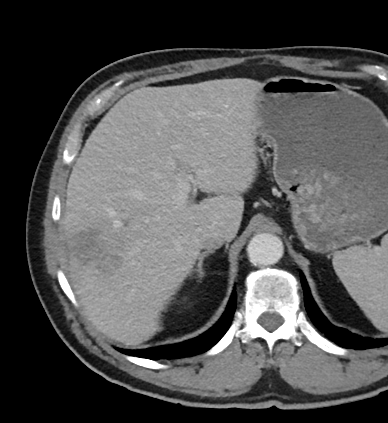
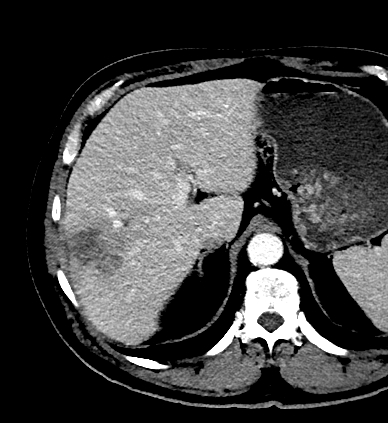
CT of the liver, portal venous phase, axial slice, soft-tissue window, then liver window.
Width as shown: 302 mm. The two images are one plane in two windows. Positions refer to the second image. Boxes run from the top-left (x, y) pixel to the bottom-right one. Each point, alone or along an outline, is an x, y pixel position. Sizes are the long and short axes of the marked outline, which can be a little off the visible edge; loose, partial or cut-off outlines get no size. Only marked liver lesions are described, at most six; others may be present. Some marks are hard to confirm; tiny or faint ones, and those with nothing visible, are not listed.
On this image: There is a hypoattenuating lesion in the right lobe. Its attenuation is about 60 HU; the adjacent liver is about 90 HU. Position: (95, 247).
Impression: Hypoattenuating lesion in the right lobe.